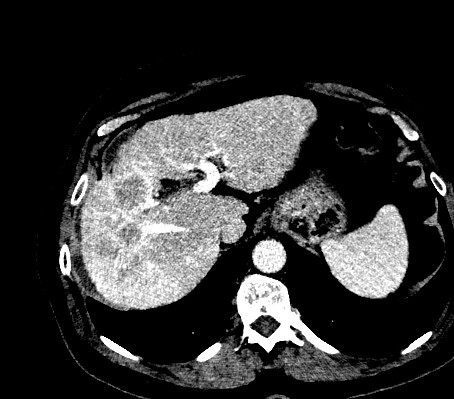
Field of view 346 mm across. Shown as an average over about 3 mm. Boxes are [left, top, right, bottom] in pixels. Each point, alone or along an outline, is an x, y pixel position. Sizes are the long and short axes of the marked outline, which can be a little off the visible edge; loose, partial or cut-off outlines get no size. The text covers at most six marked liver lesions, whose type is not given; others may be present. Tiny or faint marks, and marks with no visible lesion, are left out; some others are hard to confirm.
CT abdomen, portal venous phase, transverse slice, narrow liver window (level 80, width 150 HU).
This slice shows two marked liver lesions. (1) Round hypoattenuating lesion, 26 by 22 mm, in the right lobe, outline 131,177 138,177 142,180 143,194 134,205 121,205 115,197 114,191 116,184. (2) 16 by 15 mm hypoattenuating focal lesion in the right liver lobe, outline 128,224 134,225 139,231 138,238 131,243 125,242 120,235 121,229. Lesion 1's attenuation is about 90 HU; the adjacent liver is about 120 HU.